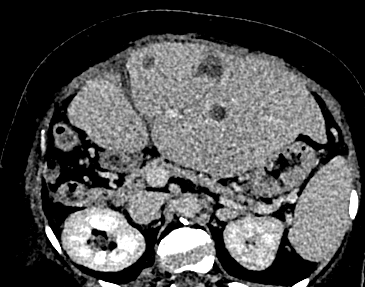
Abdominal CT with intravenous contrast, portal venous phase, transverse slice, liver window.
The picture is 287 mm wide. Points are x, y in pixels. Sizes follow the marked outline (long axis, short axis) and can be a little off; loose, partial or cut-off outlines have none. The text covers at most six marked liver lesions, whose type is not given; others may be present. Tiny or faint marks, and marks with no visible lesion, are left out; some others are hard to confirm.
- Findings: Three marked liver lesions are seen on this slice. (1) 23 x 22 mm rounded hypoattenuating, poorly enhancing focal lesion in the liver, at (211, 65). (2) Round hypoattenuating focal lesion, 13 x 12 mm, in the liver, at (218, 113). (3) 10 x 8 mm hypoattenuating, poorly enhancing focal lesion in the liver, at (148, 61).
- Appearance: Lesion 1's attenuation is about 40 HU; the adjacent liver is about 80 HU.
- Impression: Three liver lesions, the largest 2.3 cm on this slice. All are hypoattenuating to the liver.